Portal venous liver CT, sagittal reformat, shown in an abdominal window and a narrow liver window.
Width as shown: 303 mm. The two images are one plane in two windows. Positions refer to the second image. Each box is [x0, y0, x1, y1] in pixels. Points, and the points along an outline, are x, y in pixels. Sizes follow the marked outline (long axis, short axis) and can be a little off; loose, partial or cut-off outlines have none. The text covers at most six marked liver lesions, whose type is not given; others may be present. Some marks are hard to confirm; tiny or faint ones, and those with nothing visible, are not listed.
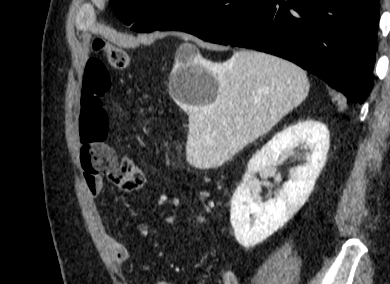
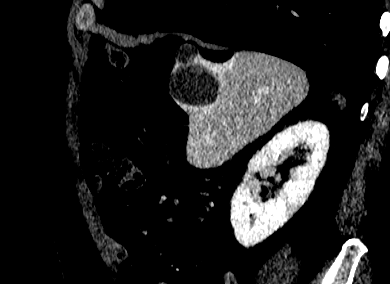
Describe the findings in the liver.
A poorly enhancing, hypoattenuating lesion is seen mostly in the right hepatic lobe, abutting the liver capsule; it measures about 5.0 x 3.5 cm on this plane.
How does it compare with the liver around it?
Its attenuation is about 45 HU; the adjacent liver is about 135 HU.
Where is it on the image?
Its edge follows 186,45 193,46 196,50 195,61 209,69 217,81 217,93 212,102 205,104 186,104 180,102 174,97 171,92 171,78 179,66 177,53 182,46.